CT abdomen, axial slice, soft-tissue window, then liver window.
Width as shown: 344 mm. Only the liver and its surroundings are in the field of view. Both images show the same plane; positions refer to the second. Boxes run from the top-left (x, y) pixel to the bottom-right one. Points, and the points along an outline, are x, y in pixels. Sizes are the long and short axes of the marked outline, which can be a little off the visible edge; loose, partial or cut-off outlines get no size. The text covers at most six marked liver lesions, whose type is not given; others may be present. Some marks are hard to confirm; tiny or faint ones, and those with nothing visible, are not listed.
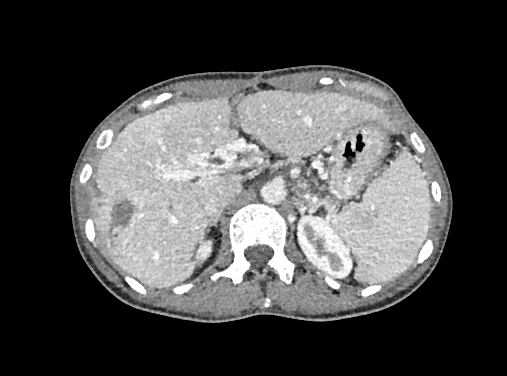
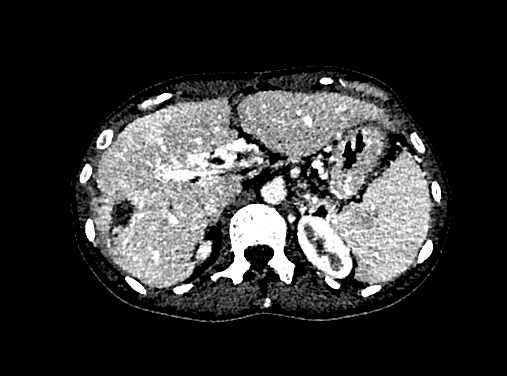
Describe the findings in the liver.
A hypoattenuating focal lesion is seen in the right hepatic lobe; it measures about 20 x 16 mm on this slice.
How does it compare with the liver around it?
Its attenuation is about 60 HU; the adjacent liver is about 155 HU. It is well defined.
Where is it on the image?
Location on the image: (111, 199) to (135, 227).